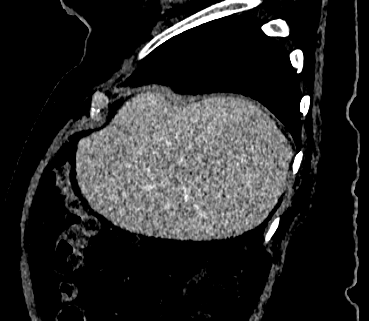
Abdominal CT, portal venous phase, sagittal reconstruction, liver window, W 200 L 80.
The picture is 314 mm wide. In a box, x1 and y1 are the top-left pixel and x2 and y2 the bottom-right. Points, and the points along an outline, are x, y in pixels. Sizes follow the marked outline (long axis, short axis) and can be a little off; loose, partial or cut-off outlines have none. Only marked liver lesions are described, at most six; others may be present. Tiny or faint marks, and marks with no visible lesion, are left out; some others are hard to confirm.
No marked lesion here. Liver attenuation is about 90 HU.